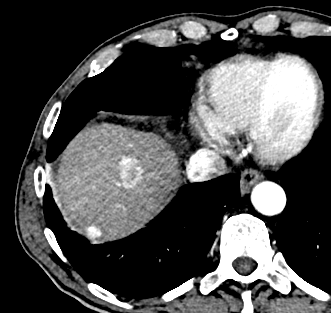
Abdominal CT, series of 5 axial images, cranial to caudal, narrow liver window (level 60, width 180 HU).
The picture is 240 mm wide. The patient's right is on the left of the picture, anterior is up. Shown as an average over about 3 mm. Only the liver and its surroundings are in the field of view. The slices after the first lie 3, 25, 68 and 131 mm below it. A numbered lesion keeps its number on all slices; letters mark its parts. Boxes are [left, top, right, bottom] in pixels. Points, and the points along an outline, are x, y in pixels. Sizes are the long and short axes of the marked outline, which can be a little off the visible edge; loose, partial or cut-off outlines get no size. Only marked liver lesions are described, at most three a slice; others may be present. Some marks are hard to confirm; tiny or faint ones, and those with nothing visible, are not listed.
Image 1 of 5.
This slice shows two marked liver lesions. (1) Hyperattenuating lesion, 2.3 x 1.9 cm, in the right liver lobe, within [118, 157, 143, 188]. (2) Rounded hyperattenuating focal lesion, 1.0 x 1.0 cm, in the right hepatic lobe, toward the back, within [89, 225, 101, 237]. Lesion 1 measures about 110 HU against about 75 HU in the liver around it. It is heterogeneous, ranging from about 80 to 135 HU.
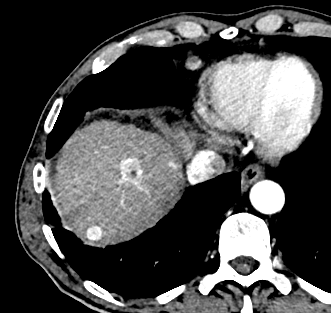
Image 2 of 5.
This slice shows three marked liver lesions. (1) 2.0 x 1.9 cm hyperattenuating focal lesion in the right lobe, within [120, 159, 142, 183]. (2) Rounded hyperattenuating lesion, 1.2 x 1.2 cm, in the right liver lobe, posteriorly, within [87, 227, 102, 242]. (3) 1.0 x 0.6 cm hyperattenuating focal lesion in the right liver lobe, within [166, 160, 178, 171]. Lesion 1's attenuation is about 110 HU; the adjacent liver is about 75 HU.
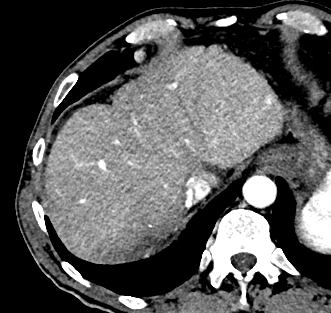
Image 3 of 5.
(4) Hyperattenuating lesion in the left lobe. Its attenuation is about 115 HU; the adjacent liver is about 85 HU. It lies at (269, 99).
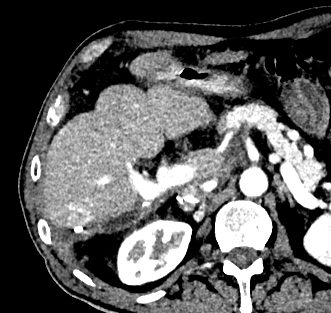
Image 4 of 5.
(5) There is a hyperattenuating lesion in the right liver lobe, toward the back. Its attenuation is about 110 HU; the adjacent liver is about 85 HU. Location on the image: (83, 217).
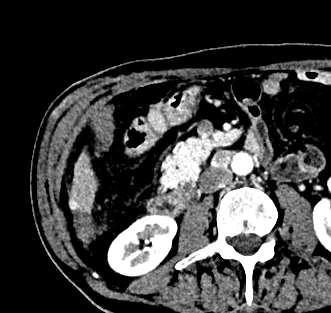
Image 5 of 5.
(6) There is a hyperattenuating focal lesion in the right hepatic lobe. Its attenuation is about 120 HU; the adjacent liver is about 75 HU. It lies at (75, 204).
IMPRESSION: Six marked liver lesions are seen on these slices in both lobes. The largest is 1.9 x 2.6 x 1.5 cm in extent (transverse x anteroposterior x craniocaudal), about 3.4 mL.